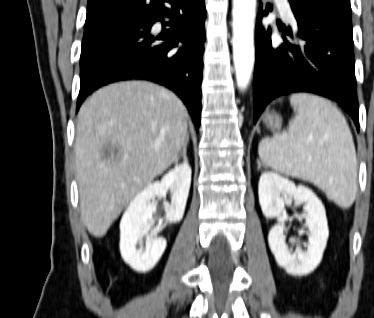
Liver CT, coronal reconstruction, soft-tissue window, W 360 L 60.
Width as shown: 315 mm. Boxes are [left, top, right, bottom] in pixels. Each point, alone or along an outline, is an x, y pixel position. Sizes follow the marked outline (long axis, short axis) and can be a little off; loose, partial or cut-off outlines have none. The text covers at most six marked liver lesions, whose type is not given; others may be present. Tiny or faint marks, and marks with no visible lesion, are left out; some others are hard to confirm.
On this image: Hypoattenuating focal lesion in the right lobe, about 26 by 20 mm. Its attenuation is about 75 HU; the adjacent liver is about 120 HU. Its attenuation is heterogeneous, from about 50 to 100 HU. Location on the image: [98, 138, 121, 168].
Impression: Hypoattenuating focal lesion in the right lobe, up to 2.6 cm here.